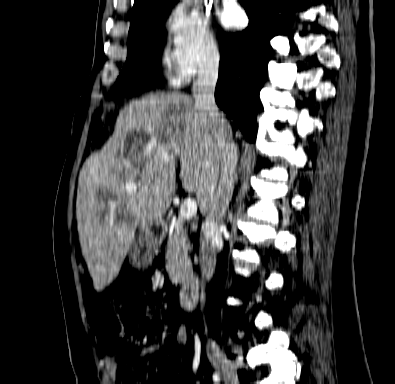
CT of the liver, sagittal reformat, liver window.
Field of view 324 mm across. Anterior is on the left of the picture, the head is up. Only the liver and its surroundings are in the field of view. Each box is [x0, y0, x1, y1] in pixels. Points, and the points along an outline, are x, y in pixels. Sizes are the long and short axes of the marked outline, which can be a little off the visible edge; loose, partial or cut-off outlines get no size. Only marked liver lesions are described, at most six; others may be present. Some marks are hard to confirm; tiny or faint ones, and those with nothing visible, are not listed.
Two focal liver lesions are marked on this plane. (1) Large hypoattenuating mass lesion, mainly in the left lobe, at (172, 123). Only its margin lies in this plane. (2) Hypoattenuating lesion, in the left liver lobe, at (112, 203). Lesion 1 is hypoattenuating to the liver parenchyma by about 25 HU (75 versus 100 HU). It may consist of adjoining lesions.